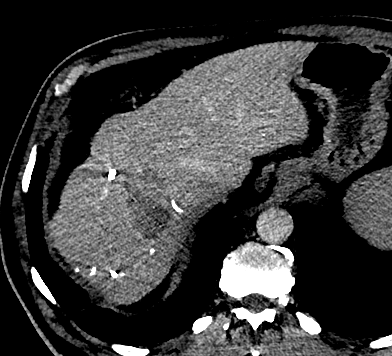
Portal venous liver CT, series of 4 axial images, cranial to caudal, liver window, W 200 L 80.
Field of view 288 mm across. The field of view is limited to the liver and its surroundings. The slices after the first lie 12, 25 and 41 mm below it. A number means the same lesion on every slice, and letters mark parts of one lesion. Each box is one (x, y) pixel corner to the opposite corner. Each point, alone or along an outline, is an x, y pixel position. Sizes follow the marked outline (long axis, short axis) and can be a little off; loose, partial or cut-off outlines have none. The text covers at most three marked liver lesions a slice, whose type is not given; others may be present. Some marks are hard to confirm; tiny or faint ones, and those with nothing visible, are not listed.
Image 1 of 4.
(1) There is a lobulated hypoattenuating lesion in the right liver lobe. Its attenuation is about 55 HU; the adjacent liver is about 80 HU. Its outline is notched, as when neighboring lesions touch. Location on the image: (146, 218).
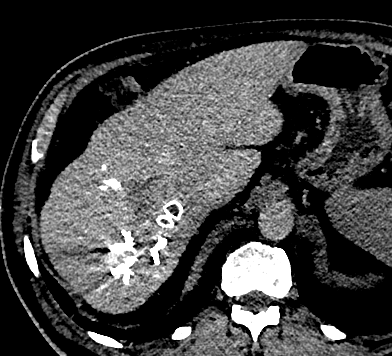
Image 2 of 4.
(1) This slice shows a hypoattenuating lesion in the right lobe. This slice passes near its lower end. Its attenuation is about 60 HU; the adjacent liver is about 90 HU. Position: (142, 189).
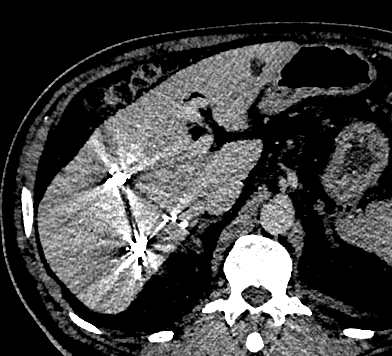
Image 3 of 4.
(2) Round hypoattenuating focal lesion in the left lobe, about 1.4 x 1.2 cm. It is hypoattenuating to the liver parenchyma by about 80 HU (5 versus 85 HU). It is well circumscribed. Position: (250, 58) to (264, 75).
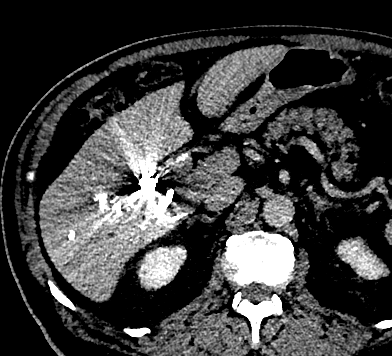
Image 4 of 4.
No liver lesion is outlined on this slice.
Impression: The scan holds two marked liver lesions in both lobes.